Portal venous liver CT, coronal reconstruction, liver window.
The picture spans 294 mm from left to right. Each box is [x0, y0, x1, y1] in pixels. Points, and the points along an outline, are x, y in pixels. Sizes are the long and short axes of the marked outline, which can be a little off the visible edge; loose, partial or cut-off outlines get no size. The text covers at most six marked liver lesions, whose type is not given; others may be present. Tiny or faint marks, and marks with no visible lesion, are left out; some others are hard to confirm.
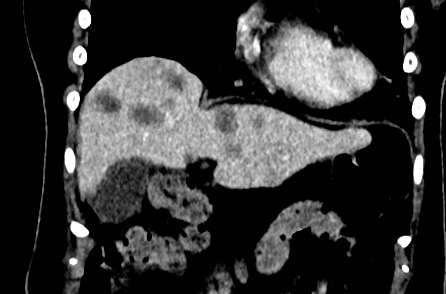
- Findings: This plane shows at least six marked areas, which belong to at least five liver lesions. (1) Ovoid poorly enhancing, hypoattenuating focal lesion, 2.4 x 1.5 cm, in the liver, outline 139,103 142,103 143,105 157,106 161,109 164,114 162,125 143,126 134,122 129,116 129,111 133,106 138,105. (2) 2.1 x 1.6 cm hypoattenuating, poorly enhancing lesion in the right liver lobe, outline 99,91 113,92 120,100 122,106 121,110 115,114 106,114 98,111 93,100 94,95. (3a) Ovoid poorly enhancing, hypoattenuating part, 2.0 x 1.4 cm, in the left hepatic lobe, outline 223,108 231,109 235,114 236,129 234,134 230,137 223,134 217,128 215,123 217,112. (4) 1.7 x 1.1 cm oval poorly enhancing, hypoattenuating focal lesion in the liver, outline 165,71 172,71 182,77 184,82 184,87 182,90 172,90 169,87 164,76. (3b) Hypoattenuating part, 1.2 x 0.9 cm, in the left liver lobe, outline 228,142 238,145 240,152 237,155 226,154 224,147. (5) Hypoattenuating focal lesion, 0.7 cm, in the left liver lobe, outline 257,117 260,117 263,120 263,123 260,126 255,126 253,123. Lesion 5 is too small to characterize.
- Appearance: Lesion 1 measures about 50 HU against about 100 HU in the liver around it.
- Impression: Multiple liver lesions in both lobes, up to 2.4 cm here. All are hypoattenuating to the liver.